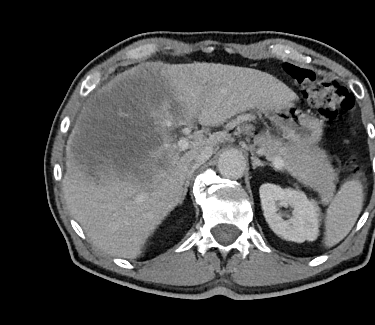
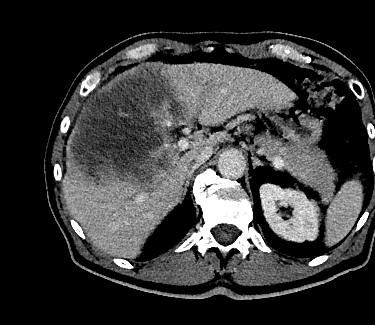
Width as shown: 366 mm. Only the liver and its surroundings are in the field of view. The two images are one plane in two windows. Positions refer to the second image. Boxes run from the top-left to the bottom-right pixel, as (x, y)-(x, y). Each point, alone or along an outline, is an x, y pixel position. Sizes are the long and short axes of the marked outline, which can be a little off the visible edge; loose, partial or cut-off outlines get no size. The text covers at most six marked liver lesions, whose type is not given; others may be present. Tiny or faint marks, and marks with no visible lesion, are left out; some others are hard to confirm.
CT of the upper abdomen with intravenous contrast, portal venous phase, transverse slice, shown in an abdominal window and a narrow liver window.
- Findings: This slice shows a lobulated hypoattenuating, poorly enhancing lesion mostly in the right hepatic lobe, about 132 by 100 mm overall.
- Appearance: It measures about 40 HU against about 85 HU in the liver around it. It may consist of adjoining lesions.
- Position: (153, 65) (161, 66) (171, 76) (179, 97) (187, 105) (187, 116) (181, 122) (175, 122) (165, 108) (152, 113) (163, 131) (159, 151) (168, 153) (171, 166) (156, 176) (150, 190) (119, 180) (96, 184) (80, 170) (70, 151) (79, 120) (92, 98) (124, 75).
- Impression: Lobulated hypoattenuating, poorly enhancing lesion mostly in the right hepatic lobe, up to 13.2 cm here.